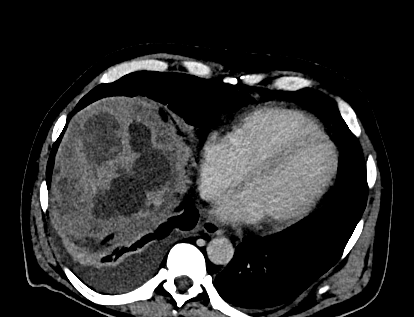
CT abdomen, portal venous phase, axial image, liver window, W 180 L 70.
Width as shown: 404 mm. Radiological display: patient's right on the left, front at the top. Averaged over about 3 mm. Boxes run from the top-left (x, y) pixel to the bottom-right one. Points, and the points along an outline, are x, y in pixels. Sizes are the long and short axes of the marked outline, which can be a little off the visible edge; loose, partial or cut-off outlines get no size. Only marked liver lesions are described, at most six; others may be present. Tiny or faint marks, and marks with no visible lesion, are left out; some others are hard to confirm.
One marked liver lesion appears as at least three separate parts on this slice. (1a) Large hypoattenuating part, in the liver, at (153, 171). This slice passes near its upper end. (1b) Hypoattenuating part in the liver, at (101, 143). It is larger on the slices below. (1c) Lobulated mildly hypoattenuating part in the right lobe, at (69, 187). This slice passes near its upper end. Part 1a measures about 15 HU against about 50 HU in the liver around it. It may consist of adjoining lesions.